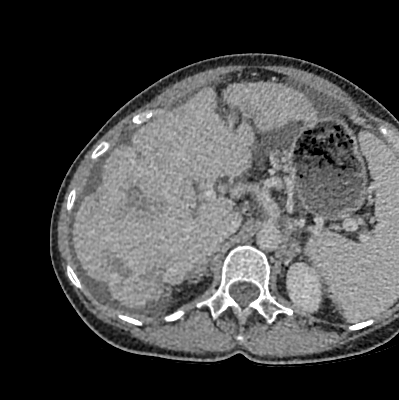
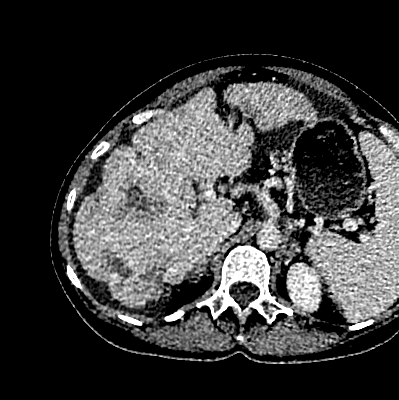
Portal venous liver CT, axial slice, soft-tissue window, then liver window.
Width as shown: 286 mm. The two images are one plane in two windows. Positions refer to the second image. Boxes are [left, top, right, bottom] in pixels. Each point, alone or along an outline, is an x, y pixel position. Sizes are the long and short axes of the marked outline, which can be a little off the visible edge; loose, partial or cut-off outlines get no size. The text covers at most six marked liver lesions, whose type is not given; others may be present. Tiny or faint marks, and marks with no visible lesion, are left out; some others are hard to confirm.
- Findings: At least two marked liver lesions are seen on this slice. (1) Hypoattenuating mass, in the right liver lobe, at (138, 202). (2) Ovoid poorly enhancing, hypoattenuating focal lesion, 22 x 12 mm, in the right hepatic lobe, outline 108,254 112,254 123,259 129,267 131,273 125,277 106,268 104,260.
- Appearance: Lesion 1 measures about 65 HU against about 95 HU in the liver around it. It is partially enhancing, ranging from about 30 to 95 HU.
- Impression: Multiple liver lesions in the right lobe.